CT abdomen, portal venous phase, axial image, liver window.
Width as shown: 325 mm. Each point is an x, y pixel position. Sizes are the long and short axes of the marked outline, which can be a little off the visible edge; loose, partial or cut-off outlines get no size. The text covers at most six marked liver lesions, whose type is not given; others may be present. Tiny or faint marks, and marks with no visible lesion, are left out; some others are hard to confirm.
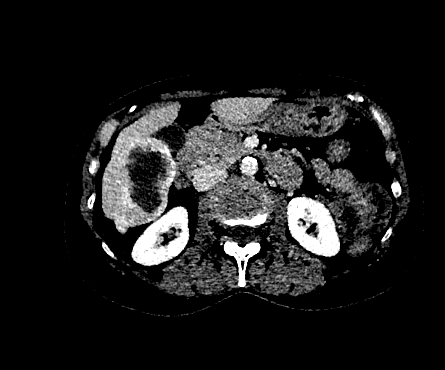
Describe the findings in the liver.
Oval hypoattenuating mass lesion in the right lobe, about 56 by 34 mm.
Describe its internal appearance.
It measures about 45 HU against about 120 HU in the liver around it. It enhances only in part. Its margin is well defined.